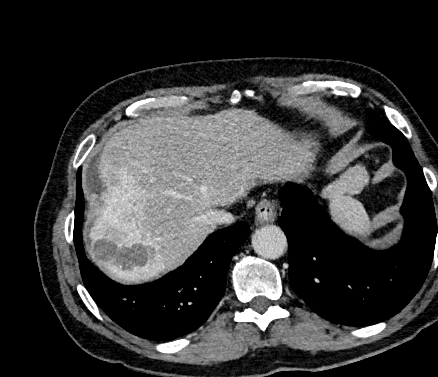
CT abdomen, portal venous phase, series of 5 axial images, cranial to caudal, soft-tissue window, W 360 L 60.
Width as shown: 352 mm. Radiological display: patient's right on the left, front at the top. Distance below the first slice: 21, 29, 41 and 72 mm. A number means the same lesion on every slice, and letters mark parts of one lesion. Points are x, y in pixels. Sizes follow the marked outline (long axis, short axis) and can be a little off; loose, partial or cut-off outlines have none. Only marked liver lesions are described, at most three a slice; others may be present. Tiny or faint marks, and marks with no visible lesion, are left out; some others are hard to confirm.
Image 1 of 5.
(1) A poorly enhancing, hypoattenuating lesion is seen in the right lobe, posteriorly; it measures about 50 by 25 mm overall on this slice. Its attenuation is about 55 HU; the adjacent liver is about 130 HU. Its outline is notched, as when neighboring lesions touch.
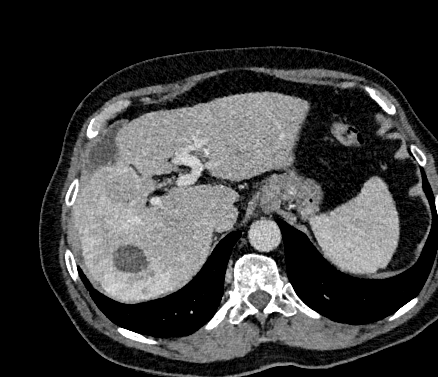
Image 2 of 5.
Two focal liver lesions are marked on this slice. (2) Hypoattenuating focal lesion, 30 by 23 mm, in the right hepatic lobe, posteriorly, at (130, 259). (3) Hypoattenuating focal lesion, 27 by 25 mm, in the right hepatic lobe, at (122, 190). Lesion 2 measures about 20 HU against about 115 HU in the liver around it. Its margin is well defined.
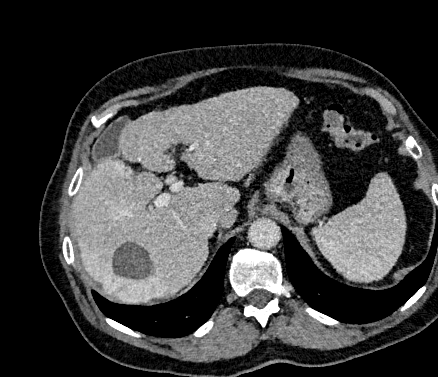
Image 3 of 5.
(2) There is a round hypoattenuating mass in the right hepatic lobe, toward the back, measuring about 34 by 29 mm. Its attenuation is about 30 HU; the adjacent liver is about 115 HU. Its margin is well defined.
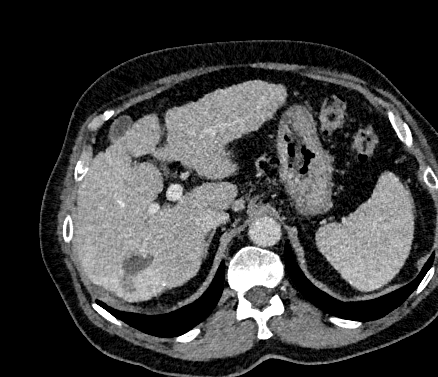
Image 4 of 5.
(2) There is a hypoattenuating mass lesion in the right hepatic lobe, posteriorly, measuring about 32 by 17 mm overall. It measures about 30 HU against about 120 HU in the liver around it. It is partially enhancing, ranging from about 5 to 85 HU.
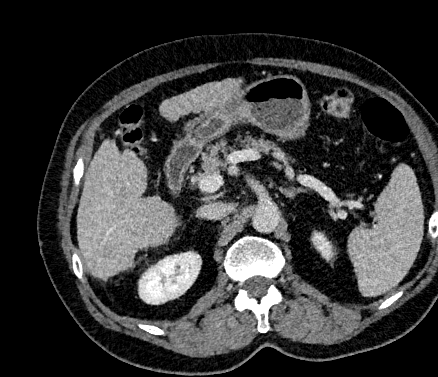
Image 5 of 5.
(4) A round hypoattenuating lesion is seen in the right liver lobe, posteriorly; it measures about 10 by 9 mm on this slice. It measures about 95 HU against about 115 HU in the liver around it. Location on the image: (107, 251).
Summary: These slices show four marked liver lesions in the right lobe. The largest by volume spans 33 mm transverse, 40 mm anteroposterior and 36 mm craniocaudal, volume about 16 mL.